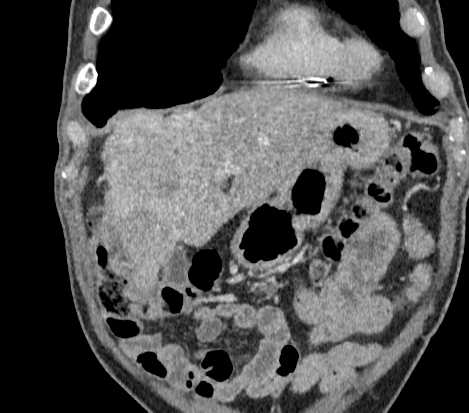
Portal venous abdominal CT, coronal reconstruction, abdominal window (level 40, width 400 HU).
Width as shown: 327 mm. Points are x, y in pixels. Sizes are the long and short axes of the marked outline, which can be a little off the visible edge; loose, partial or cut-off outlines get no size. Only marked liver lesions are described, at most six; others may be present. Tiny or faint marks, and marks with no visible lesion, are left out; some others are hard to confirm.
This plane shows a mass in the liver, about 5.2 x 4.2 cm. Location on the image: (147, 160).